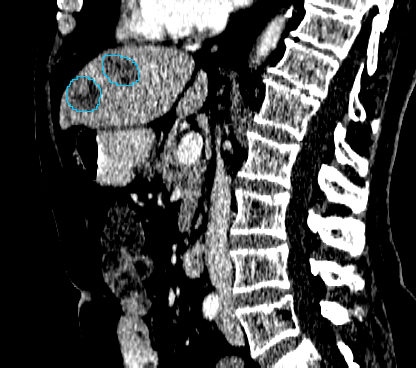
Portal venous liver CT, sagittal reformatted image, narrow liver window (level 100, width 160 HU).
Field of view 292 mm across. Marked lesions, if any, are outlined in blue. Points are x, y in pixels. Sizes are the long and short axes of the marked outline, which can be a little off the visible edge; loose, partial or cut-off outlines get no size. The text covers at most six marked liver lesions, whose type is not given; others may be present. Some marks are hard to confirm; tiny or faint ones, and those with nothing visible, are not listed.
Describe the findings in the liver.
This plane shows two marked areas that join into one lesion outside it. (1a) 25 by 24 mm rounded hypoattenuating part in the left hepatic lobe, at (83, 94). (1b) Oval hypoattenuating part, 28 by 19 mm, in the left lobe, at (124, 72).
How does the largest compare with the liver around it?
Part 1a measures about 65 HU against about 105 HU in the liver around it. It enhances only in part, measuring from about 35 to 105 HU.